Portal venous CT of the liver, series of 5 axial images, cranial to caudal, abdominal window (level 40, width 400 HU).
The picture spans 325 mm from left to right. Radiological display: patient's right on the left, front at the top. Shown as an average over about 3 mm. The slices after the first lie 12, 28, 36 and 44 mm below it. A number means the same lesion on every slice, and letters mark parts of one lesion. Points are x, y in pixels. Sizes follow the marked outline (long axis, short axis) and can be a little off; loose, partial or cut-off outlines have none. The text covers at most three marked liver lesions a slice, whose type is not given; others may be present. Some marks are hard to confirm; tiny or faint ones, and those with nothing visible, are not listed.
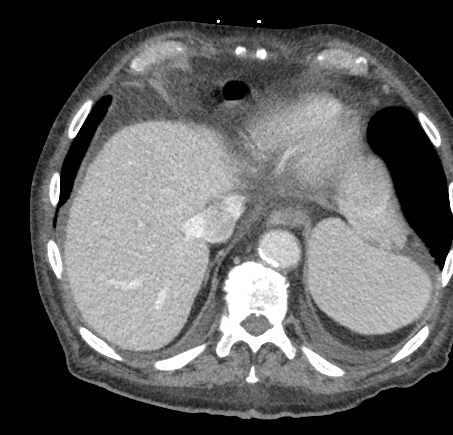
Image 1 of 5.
(1) A hypoattenuating mass is seen in the left hepatic lobe. It is larger on the slices below. It is hypoattenuating to the liver parenchyma by about 25 HU (100 versus 125 HU). It shows heterogeneous contrast enhancement, from about 45 to 125 HU. Location on the image: (369, 181).
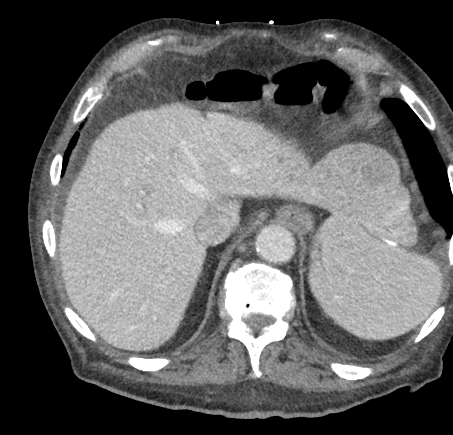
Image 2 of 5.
This slice shows two marked liver lesions. (1) Large faintly hypoattenuating mass lesion, mostly in the left hepatic lobe, at (372, 180). (2) 0.5 cm hypoattenuating lesion in the left lobe, at (280, 159). At this size, lesion 2 is too small to characterize. Lesion 1's attenuation is about 100 HU; the adjacent liver is about 110 HU.
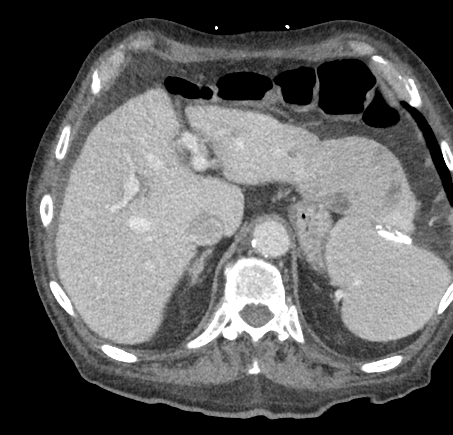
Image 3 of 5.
Two marked liver lesions are seen on this slice. (1) Large heterogeneously enhancing lesion mainly in the left lobe, subcapsular, at (365, 180). (3) 0.7 cm hypoattenuating lesion in the left hepatic lobe, at (292, 153). Lesion 3 is too small to characterize. Lesion 1 ranges from about 60 to 125 HU.
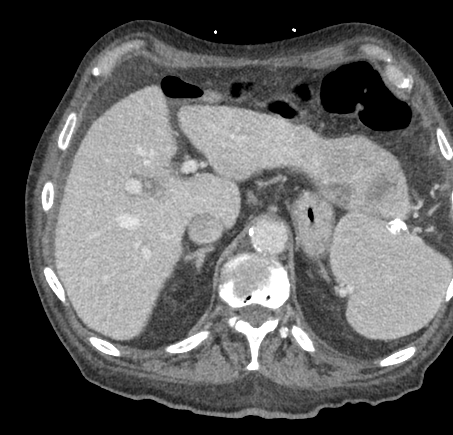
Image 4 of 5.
(1) Oval slightly hypoattenuating lesion mainly in the left lobe, abutting the liver capsule, about 6.8 x 5.2 cm. It is hypoattenuating to the liver parenchyma by about 15 HU (100 versus 115 HU). It shows heterogeneous contrast enhancement, from about 55 to 125 HU.
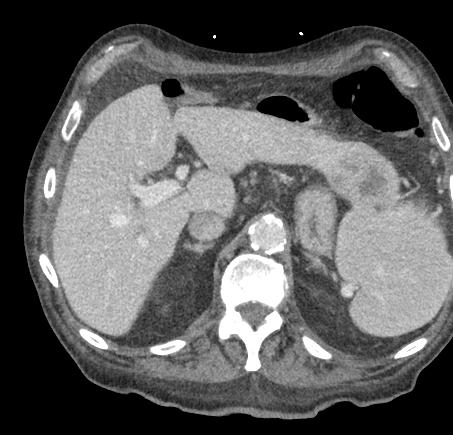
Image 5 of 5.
(1) There is a hypoattenuating lesion in the left liver lobe, subcapsular, measuring about 4.8 x 3.8 cm. It is hypoattenuating to the liver parenchyma by about 25 HU (95 versus 120 HU). It enhances unevenly, from about 45 to 120 HU.
Conclusion: The scan holds three marked liver lesions in the left lobe.